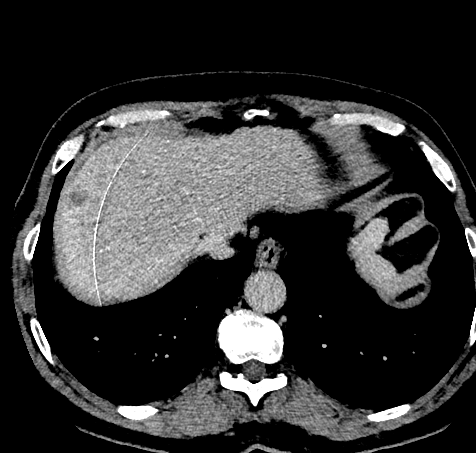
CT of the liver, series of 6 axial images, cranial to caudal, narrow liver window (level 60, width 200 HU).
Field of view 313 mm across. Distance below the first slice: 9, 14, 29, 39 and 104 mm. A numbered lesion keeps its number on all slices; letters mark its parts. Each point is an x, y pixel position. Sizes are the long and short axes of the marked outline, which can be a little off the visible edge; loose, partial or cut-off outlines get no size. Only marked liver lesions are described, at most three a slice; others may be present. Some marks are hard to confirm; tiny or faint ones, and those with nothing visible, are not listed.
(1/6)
(1) This slice shows a rounded hypoattenuating lesion in the right hepatic lobe, about 11 by 10 mm. It measures about 55 HU against about 90 HU in the liver around it. Position: (77, 197).
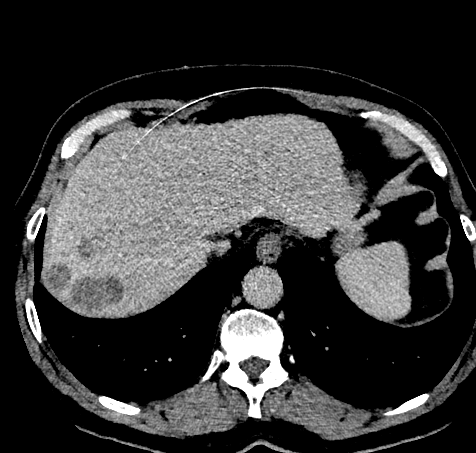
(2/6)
Two marked liver lesions are seen on this slice. (2) Hypoattenuating mass lesion in the right liver lobe, posteriorly, 53 by 23 mm overall, at (88, 294). (3) 12 by 12 mm rounded hypoattenuating lesion in the right lobe, at (86, 249). Lesion 2 is hypoattenuating to the liver parenchyma by about 35 HU (50 versus 85 HU). It may consist of adjoining lesions.
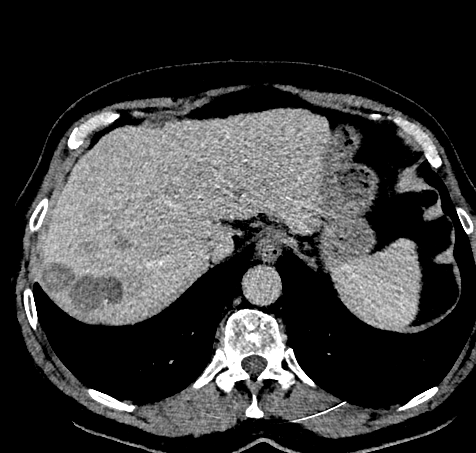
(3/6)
This slice shows at least two marked liver lesions. (2) Lobulated hypoattenuating mass lesion in the right hepatic lobe, posteriorly, 56 by 24 mm overall, at (87, 294). (4) Hypoattenuating focal lesion, in the right liver lobe, at (121, 242). It is larger on the slices below. Lesion 2 measures about 50 HU against about 85 HU in the liver around it. Its outline is notched, as when neighboring lesions touch.
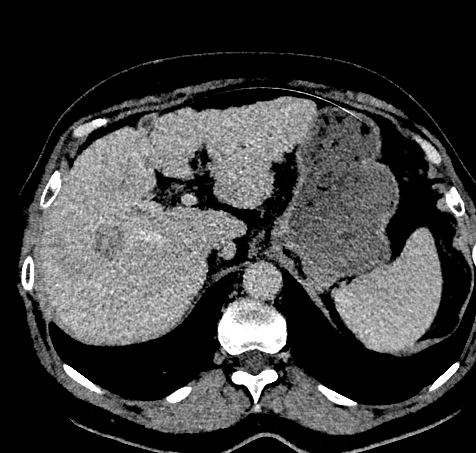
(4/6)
(4) This slice shows a hypoattenuating lesion in the right lobe, about 23 by 20 mm. It is hypoattenuating to the liver parenchyma by about 25 HU (60 versus 85 HU).
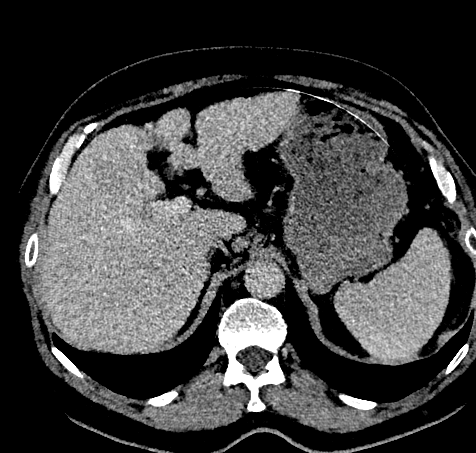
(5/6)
(5) A slightly hypoattenuating focal lesion is seen mostly in the right hepatic lobe. Its attenuation is about 75 HU; the adjacent liver is about 85 HU. Position: (110, 174).
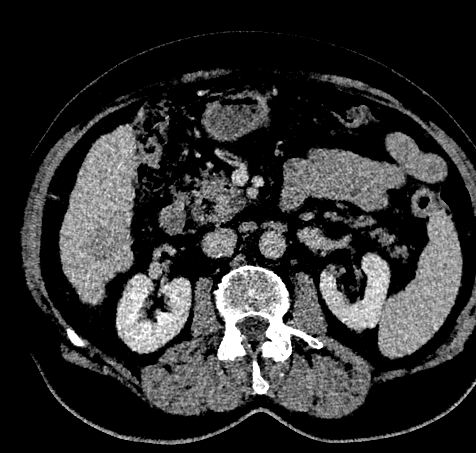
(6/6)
(6) A faintly hypoattenuating lesion is seen in the right liver lobe; it measures about 24 by 22 mm on this slice. It is hypoattenuating to the liver parenchyma by about 15 HU (65 versus 80 HU).
Conclusion: These slices show six marked liver lesions in the right lobe. The largest is 5.5 x 3.3 x 2.6 cm in extent (transverse x anteroposterior x craniocaudal), about 17 mL.